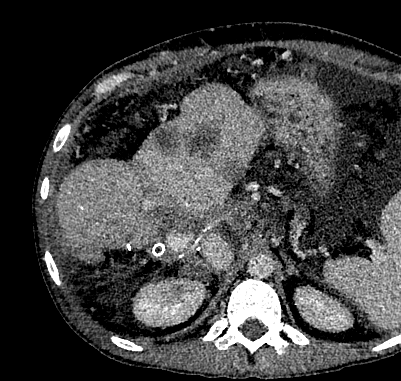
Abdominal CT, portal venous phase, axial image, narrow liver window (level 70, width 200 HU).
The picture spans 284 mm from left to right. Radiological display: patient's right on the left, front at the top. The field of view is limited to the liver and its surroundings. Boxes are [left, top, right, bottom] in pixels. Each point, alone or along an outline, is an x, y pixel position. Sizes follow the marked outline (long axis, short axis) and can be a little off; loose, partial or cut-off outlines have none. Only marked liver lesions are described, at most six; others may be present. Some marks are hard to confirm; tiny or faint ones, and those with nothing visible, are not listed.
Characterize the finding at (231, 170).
Round hypoattenuating lesion in the left lobe. This slice passes near its lower end. It measures about 50 HU against about 80 HU in the liver around it.
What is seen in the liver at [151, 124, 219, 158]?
Poorly enhancing, hypoattenuating mass in the liver, about 49 by 25 mm. Its attenuation is about 45 HU; the adjacent liver is about 80 HU.